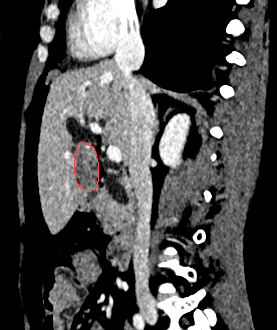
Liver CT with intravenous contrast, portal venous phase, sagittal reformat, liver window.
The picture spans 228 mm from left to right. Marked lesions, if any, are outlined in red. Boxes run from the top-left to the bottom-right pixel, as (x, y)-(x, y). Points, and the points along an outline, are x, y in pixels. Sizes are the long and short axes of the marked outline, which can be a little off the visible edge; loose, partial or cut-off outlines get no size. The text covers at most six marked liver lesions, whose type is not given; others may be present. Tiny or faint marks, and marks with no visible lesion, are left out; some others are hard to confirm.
A hypoattenuating lesion is seen in the liver, abutting the liver capsule; it measures about 38 by 19 mm on this plane. It measures about 65 HU against about 95 HU in the liver around it.